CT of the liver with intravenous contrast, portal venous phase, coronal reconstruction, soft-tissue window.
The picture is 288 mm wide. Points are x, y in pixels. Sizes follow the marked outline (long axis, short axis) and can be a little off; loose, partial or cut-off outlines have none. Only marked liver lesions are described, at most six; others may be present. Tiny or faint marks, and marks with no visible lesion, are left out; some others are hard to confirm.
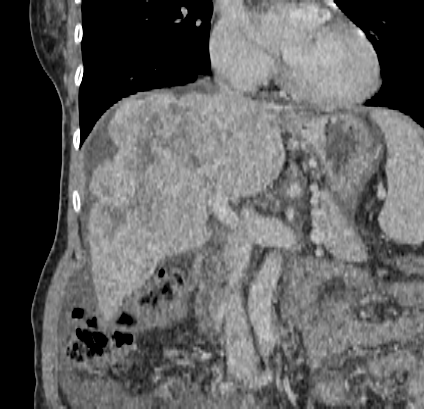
Findings: This plane shows a large hypoattenuating mass in the right lobe. It measures about 70 HU against about 95 HU in the liver around it. It is partially enhancing, ranging from about 30 to 105 HU. It may consist of adjoining lesions. Location on the image: (168, 130).
Conclusion: Large hypoattenuating mass in the right lobe on this plane.